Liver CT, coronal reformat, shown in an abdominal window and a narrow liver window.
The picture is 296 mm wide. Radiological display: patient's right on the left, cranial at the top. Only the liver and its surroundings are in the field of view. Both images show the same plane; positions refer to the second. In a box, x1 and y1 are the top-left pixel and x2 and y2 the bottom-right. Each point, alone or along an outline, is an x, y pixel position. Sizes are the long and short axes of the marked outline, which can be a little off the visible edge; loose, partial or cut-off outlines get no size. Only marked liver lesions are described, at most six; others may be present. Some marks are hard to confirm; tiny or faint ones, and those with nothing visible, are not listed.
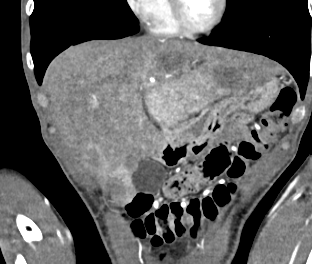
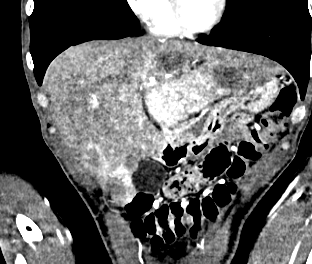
This plane shows at least three marked liver lesions. (1) Large hypoattenuating mass in the left hepatic lobe, subcapsular, at (238, 71). (2) Hypoattenuating focal lesion, 23 by 19 mm, in the liver, within x1=103 y1=178 x2=125 y2=200. (3) Round hypoattenuating lesion, 13 by 11 mm, in the liver, within x1=125 y1=156 x2=136 y2=168. Lesion 1's attenuation is about 65 HU; the adjacent liver is about 90 HU. Its attenuation is heterogeneous, from about 35 to 95 HU. It could be a cluster of lesions or two adjacent lesions that have merged.